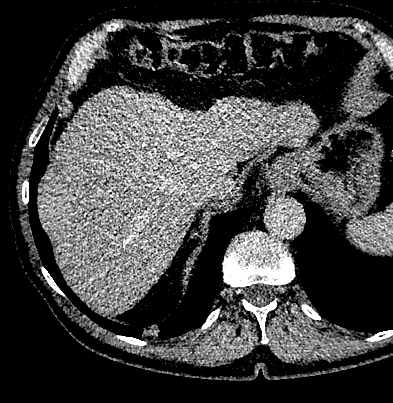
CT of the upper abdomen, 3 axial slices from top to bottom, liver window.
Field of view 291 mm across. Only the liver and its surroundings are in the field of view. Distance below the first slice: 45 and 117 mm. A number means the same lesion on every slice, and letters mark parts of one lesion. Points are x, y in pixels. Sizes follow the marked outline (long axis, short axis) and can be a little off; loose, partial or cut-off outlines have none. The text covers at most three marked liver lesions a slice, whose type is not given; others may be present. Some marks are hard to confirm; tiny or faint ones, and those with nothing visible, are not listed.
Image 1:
No liver lesion is outlined on this slice. Liver attenuation is about 65 HU.
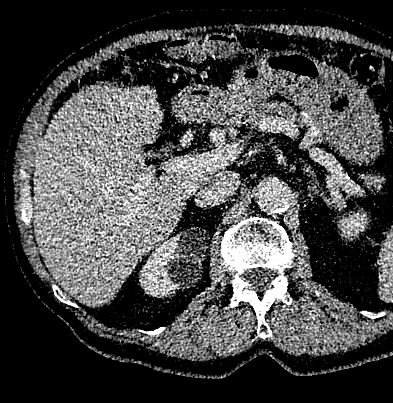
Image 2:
No marked lesion here. Liver attenuation is about 70 HU.
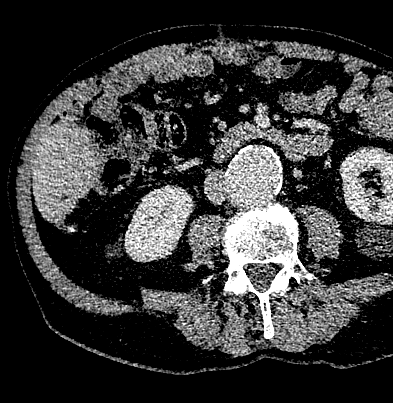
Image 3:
(1) Hypoattenuating focal lesion in the right lobe, about 4 mm. It is too small to characterize. Position: (64, 197).
Impression: One liver lesion is marked in the scan in the right lobe.